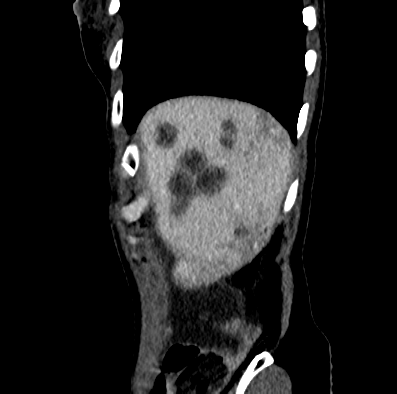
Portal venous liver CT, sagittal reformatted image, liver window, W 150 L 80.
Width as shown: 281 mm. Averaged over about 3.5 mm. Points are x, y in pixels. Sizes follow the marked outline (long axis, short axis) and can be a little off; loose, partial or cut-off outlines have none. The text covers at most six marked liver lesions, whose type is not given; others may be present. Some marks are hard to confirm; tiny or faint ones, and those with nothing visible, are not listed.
Description: This plane shows four marked areas, which belong to three liver lesions. (1a) Lobulated hypoattenuating, poorly enhancing part in the right hepatic lobe, 5.1 x 3.7 cm overall, at (194, 175). (2) Rounded poorly enhancing, hypoattenuating focal lesion, 1.9 x 1.8 cm, in the right lobe, at (165, 134). (1b) Poorly enhancing, hypoattenuating part, 2.1 x 1.2 cm, in the right hepatic lobe, at (228, 129). (3) 1.0 x 0.9 cm round hypoattenuating lesion in the right hepatic lobe, at (241, 231). Part 1a is hypoattenuating to the liver parenchyma by about 50 HU (45 versus 95 HU). It could be a cluster of lesions or two adjacent lesions that have merged.
IMPRESSION: Multiple liver lesions in the right lobe, up to 5.1 cm here. All are hypoattenuating to the liver.